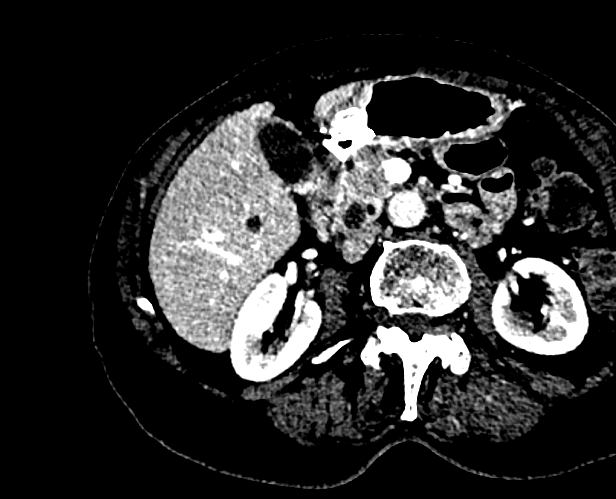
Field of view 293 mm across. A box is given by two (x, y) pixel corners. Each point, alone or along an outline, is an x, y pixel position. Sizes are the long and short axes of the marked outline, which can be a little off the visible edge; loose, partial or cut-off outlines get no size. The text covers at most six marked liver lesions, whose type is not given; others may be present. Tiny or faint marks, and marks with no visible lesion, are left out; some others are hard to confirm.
CT of the liver, axial slice, liver window, W 200 L 120.
FINDINGS: There is a hypoattenuating focal lesion in the right lobe, measuring about 0.8 cm. At this size it is too small to characterize. Location on the image: (246, 216)-(261, 230).
Conclusion: Hypoattenuating focal lesion, 8 mm, in the right lobe.